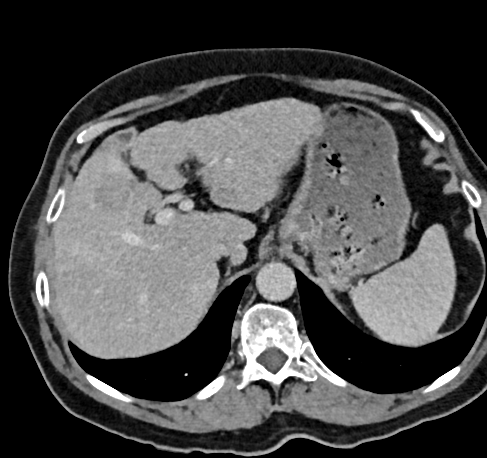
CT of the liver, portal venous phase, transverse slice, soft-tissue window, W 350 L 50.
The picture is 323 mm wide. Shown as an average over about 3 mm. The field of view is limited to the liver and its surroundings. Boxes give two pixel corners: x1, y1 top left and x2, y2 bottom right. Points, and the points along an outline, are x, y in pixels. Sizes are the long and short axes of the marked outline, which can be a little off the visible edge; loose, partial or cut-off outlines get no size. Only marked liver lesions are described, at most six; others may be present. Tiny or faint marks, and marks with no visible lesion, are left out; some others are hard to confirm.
- Findings: This slice shows a round hypoattenuating lesion in the right liver lobe, about 2.9 x 2.5 cm.
- Appearance: It measures about 80 HU against about 100 HU in the liver around it.
- Position: x1=94 y1=174 x2=133 y2=212.
- Impression: Round hypoattenuating lesion in the right liver lobe, 2.9 cm on this slice.